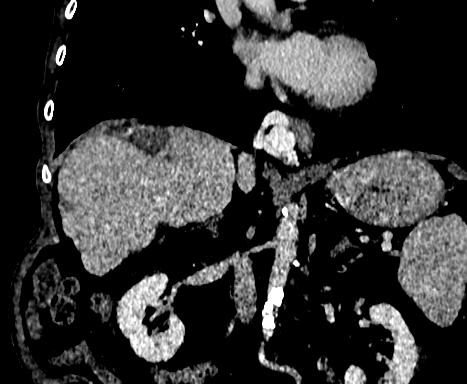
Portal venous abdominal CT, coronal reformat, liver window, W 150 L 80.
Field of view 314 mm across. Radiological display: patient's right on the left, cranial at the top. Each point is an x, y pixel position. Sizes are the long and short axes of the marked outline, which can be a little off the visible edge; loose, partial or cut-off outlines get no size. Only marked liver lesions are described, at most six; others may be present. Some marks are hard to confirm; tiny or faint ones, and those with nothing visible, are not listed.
Two marked liver lesions are seen on this plane. (1) Oval hypoattenuating, poorly enhancing lesion, 2.9 x 1.8 cm, in the right lobe, at (151, 141). (2) Hypoattenuating lesion, 0.4 cm, in the right hepatic lobe, at (169, 157). At this size, lesion 2 is too small to characterize. Lesion 1 measures about 45 HU against about 80 HU in the liver around it.